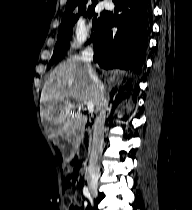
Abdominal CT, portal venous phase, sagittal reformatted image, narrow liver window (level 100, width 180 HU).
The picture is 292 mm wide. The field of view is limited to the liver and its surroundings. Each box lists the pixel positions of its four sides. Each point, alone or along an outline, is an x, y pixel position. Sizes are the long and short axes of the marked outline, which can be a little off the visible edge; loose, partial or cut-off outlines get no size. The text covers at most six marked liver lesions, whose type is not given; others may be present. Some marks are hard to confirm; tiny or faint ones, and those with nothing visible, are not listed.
- Findings: One marked liver lesion appears as at least two separate parts on this plane. (1a) Large hypoattenuating part, mainly in the left lobe, at (66, 139). (1b) Hypoattenuating part, in the liver, at (72, 100).
- Appearance: Part 1a measures about 85 HU against about 105 HU in the liver around it. It may consist of adjoining lesions.